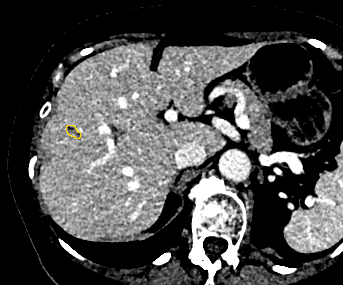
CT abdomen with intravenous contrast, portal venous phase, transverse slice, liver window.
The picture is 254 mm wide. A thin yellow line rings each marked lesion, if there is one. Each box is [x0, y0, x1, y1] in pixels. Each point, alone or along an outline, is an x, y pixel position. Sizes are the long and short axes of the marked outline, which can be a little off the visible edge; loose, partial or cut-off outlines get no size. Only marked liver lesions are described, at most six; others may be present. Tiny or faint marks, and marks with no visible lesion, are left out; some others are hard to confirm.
FINDINGS: An ovoid hypoattenuating focal lesion is seen in the right hepatic lobe; it measures about 12 by 6 mm on this slice. It is hypoattenuating to the liver parenchyma by about 35 HU (90 versus 125 HU).
Impression: Ovoid hypoattenuating focal lesion in the right hepatic lobe, up to 1.2 cm here.